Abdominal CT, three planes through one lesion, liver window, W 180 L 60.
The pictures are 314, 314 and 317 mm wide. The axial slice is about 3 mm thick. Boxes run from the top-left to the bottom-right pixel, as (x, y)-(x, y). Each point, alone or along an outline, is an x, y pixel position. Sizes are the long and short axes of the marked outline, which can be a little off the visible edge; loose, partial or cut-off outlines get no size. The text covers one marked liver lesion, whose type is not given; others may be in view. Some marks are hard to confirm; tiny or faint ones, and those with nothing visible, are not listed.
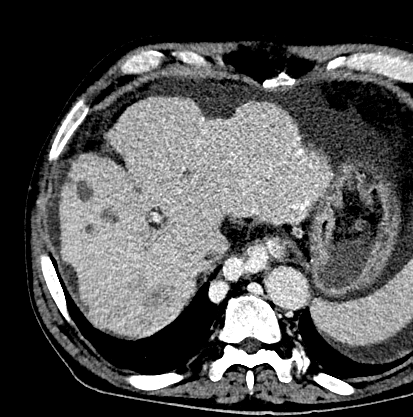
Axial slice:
A mildly hypoattenuating lesion is seen in the right lobe, posteriorly. It measures about 75 HU against about 90 HU in the liver around it. Position: (160, 294).
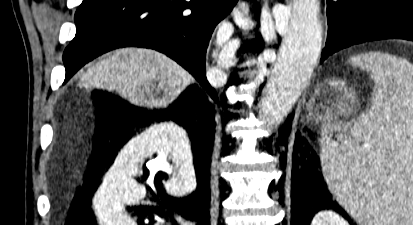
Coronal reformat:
Location on the image: (159, 85).
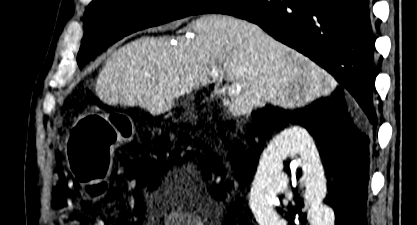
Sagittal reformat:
Position: (293, 91).
IMPRESSION: Mildly hypoattenuating lesion in the right lobe.